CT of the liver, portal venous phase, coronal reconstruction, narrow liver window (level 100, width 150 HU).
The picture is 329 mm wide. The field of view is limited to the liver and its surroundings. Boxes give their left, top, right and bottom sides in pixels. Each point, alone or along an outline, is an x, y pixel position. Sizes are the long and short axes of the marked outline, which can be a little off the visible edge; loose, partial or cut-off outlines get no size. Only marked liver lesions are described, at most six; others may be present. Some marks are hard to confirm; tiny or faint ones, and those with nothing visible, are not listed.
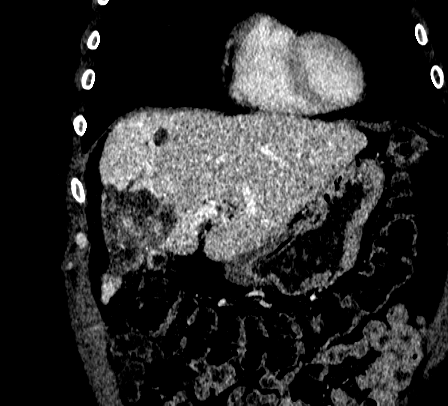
{"findings": "This plane shows at least two marked liver lesions. (1) Large hypoattenuating lesion in the liver, subcapsular, at (133, 222). This plane passes near its edge. (2) 1.3 x 1.0 cm hypoattenuating, poorly enhancing lesion in the liver, outline (159, 129) (164, 129) (167, 133) (167, 139) (162, 145) (156, 145) (154, 142) (155, 132).", "appearance": "Lesion 1 is hypoattenuating to the liver parenchyma by about 60 HU (60 versus 120 HU). It enhances only in part, measuring from about 30 to 95 HU.", "impression": "Multiple liver lesions."}